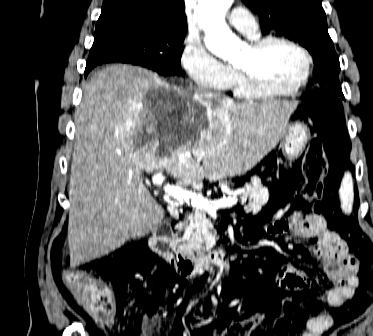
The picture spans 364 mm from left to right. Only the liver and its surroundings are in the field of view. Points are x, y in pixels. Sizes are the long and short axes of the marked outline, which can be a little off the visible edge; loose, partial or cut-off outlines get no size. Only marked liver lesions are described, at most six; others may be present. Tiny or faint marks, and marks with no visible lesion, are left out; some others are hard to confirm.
Abdominal CT, coronal reformatted image, liver window.
This plane shows a large hypoattenuating lesion in the liver. It measures about 45 HU against about 85 HU in the liver around it. Its attenuation is heterogeneous, from about 20 to 100 HU. Location on the image: (174, 120).